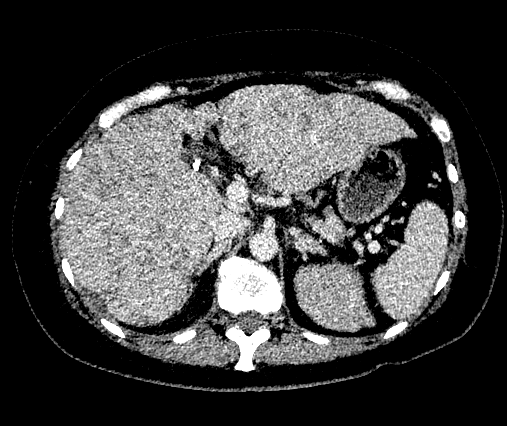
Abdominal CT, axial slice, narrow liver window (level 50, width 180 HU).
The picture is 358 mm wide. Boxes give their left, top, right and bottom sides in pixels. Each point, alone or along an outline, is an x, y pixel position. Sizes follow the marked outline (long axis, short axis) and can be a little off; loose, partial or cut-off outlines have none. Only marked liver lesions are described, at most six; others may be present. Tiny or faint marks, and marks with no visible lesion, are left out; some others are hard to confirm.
- Findings: At least two marked liver lesions are seen on this slice. (1) Hypoattenuating lesion, in the left liver lobe, at (237, 149). (2) Hypoattenuating lesion, in the right liver lobe, toward the back, at (109, 292).
- Impression: Multiple liver lesions in both lobes.